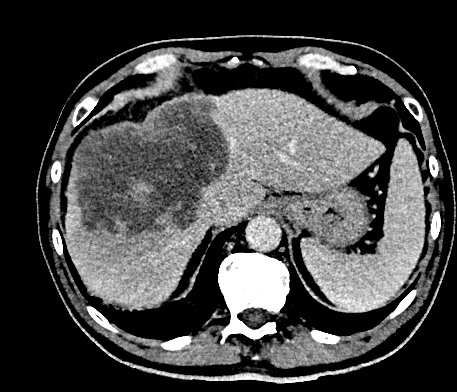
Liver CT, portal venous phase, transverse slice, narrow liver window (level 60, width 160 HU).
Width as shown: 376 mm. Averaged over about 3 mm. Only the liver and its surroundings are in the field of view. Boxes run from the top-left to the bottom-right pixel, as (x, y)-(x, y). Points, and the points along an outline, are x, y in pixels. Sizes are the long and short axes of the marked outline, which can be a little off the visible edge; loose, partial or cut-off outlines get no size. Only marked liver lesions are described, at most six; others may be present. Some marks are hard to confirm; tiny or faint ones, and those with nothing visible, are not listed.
Hypoattenuating, poorly enhancing mass lesion mostly in the right hepatic lobe, about 148 by 112 mm. Its attenuation is about 35 HU; the adjacent liver is about 80 HU. Outline: (199, 98) (207, 98) (214, 104) (211, 115) (227, 142) (228, 156) (224, 172) (201, 189) (195, 221) (184, 229) (167, 225) (130, 237) (87, 230) (82, 224) (74, 187) (78, 152) (85, 138) (104, 126) (149, 130) (160, 109).